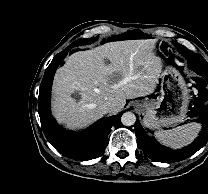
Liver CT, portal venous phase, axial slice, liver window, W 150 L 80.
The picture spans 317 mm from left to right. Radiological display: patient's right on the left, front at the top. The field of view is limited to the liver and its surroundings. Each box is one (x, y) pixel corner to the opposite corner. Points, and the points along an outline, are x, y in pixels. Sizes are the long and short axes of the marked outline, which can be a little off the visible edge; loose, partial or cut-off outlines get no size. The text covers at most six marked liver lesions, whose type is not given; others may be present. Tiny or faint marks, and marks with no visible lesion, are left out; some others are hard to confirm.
On this image: Five marked liver lesions are seen on this slice. (1) 2.6 x 1.8 cm oval hypoattenuating focal lesion in the left liver lobe, within (107, 72) to (122, 84). (2) Round poorly enhancing, hypoattenuating lesion, 1.6 x 1.5 cm, in the right lobe, within (71, 91) to (80, 101). (3) Hypoattenuating focal lesion in the left lobe, at (141, 68). (4) 1.0 x 0.9 cm poorly enhancing, hypoattenuating focal lesion in the left lobe, within (104, 59) to (110, 64). (5) Hypoattenuating lesion in the right hepatic lobe, toward the back, at (63, 125). This slice passes near its upper end. Lesion 1's attenuation is about 70 HU; the adjacent liver is about 100 HU.
Impression: Multiple liver lesions in both lobes. All are hypoattenuating to the liver.